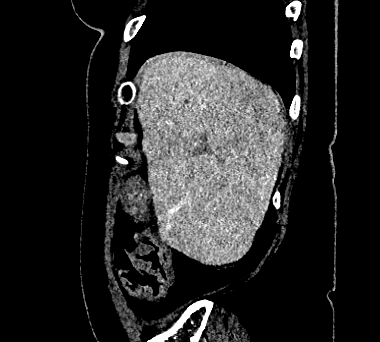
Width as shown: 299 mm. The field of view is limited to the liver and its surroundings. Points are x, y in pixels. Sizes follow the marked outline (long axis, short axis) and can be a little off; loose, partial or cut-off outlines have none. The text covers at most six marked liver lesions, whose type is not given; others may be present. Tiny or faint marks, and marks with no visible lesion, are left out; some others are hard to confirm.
Portal venous CT of the liver, sagittal reconstruction, liver window.
Description: Round hypoattenuating lesion in the right lobe, about 21 by 19 mm. It is hypoattenuating to the liver parenchyma by about 30 HU (75 versus 105 HU).
Conclusion: Round hypoattenuating lesion, 2.1 cm, in the right lobe.